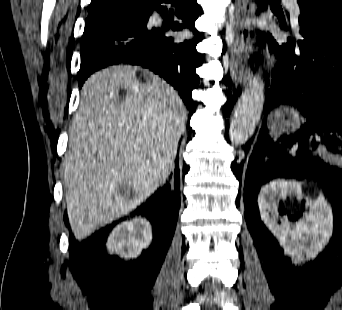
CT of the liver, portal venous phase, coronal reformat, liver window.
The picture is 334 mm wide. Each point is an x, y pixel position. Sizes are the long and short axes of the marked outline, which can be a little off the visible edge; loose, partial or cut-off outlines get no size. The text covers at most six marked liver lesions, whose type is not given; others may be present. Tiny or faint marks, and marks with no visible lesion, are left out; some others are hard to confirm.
Three focal liver lesions are marked on this plane. (1) Hypoattenuating lesion, 24 x 18 mm, in the right liver lobe, at (124, 189). (2) 18 x 14 mm hypoattenuating, poorly enhancing lesion in the right lobe, subcapsular, at (144, 77). (3) Hypoattenuating, poorly enhancing lesion, 15 x 13 mm, in the right liver lobe, at (123, 93). Lesion 1 is hypoattenuating to the liver parenchyma by about 35 HU (60 versus 95 HU).